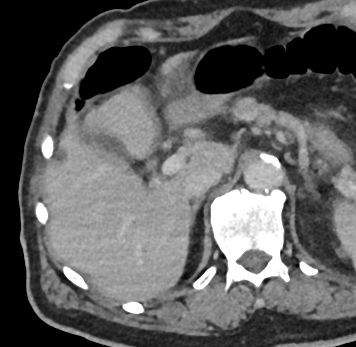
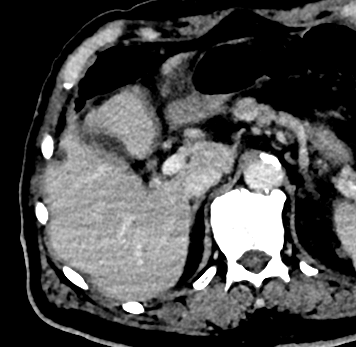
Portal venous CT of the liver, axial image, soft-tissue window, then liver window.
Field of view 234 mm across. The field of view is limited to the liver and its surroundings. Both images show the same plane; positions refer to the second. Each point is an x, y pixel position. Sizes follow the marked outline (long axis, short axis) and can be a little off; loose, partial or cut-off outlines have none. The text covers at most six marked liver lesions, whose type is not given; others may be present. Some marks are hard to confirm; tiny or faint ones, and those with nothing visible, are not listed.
On this image: A hypoattenuating focal lesion is seen in the right liver lobe; it measures about 10 by 8 mm on this slice. It is hypoattenuating to the liver parenchyma by about 75 HU (25 versus 100 HU). It lies at (60, 156).
Summary: Hypoattenuating focal lesion in the right liver lobe, 1.0 cm on this slice.